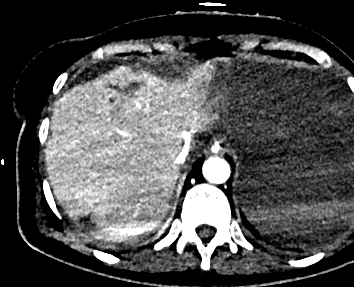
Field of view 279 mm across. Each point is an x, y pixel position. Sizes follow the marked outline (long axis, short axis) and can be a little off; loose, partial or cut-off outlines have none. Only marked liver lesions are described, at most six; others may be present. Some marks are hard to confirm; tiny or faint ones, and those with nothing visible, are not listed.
CT abdomen with intravenous contrast, portal venous phase, axial slice, narrow liver window (level 90, width 150 HU).
Two focal liver lesions are marked on this slice. (1) Hypoattenuating lesion, in the liver, at (133, 86). It is larger on the slices below. (2) Hypoattenuating lesion, 4 mm, in the right hepatic lobe, anteriorly, at (111, 100). At this size, lesion 2 is too small to characterize.